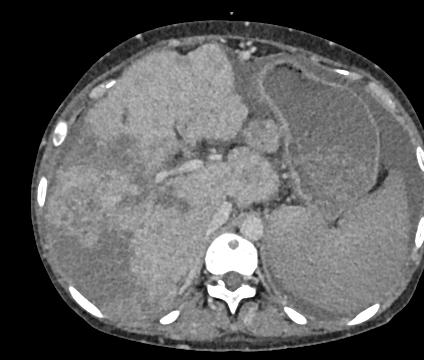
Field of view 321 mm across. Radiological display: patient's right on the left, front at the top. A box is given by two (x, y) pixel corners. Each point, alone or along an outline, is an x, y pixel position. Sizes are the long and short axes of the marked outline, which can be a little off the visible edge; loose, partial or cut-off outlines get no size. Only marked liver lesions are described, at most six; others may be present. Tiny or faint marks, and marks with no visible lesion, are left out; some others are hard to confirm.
Portal venous CT of the liver, axial slice, abdominal window (level 50, width 400 HU).
Findings: One marked liver lesion appears as at least two separate parts on this slice. (1a) Large hypoattenuating part, in the right liver lobe, at (99, 255). (1b) 10 x 6 mm oval hypoattenuating part in the right hepatic lobe, toward the front, outline (125, 109) (128, 111) (128, 118) (125, 122) (123, 122) (121, 116). Part 1a is hypoattenuating to the liver parenchyma by about 40 HU (50 versus 90 HU). It is partially enhancing, ranging from about 30 to 85 HU. Its outline is notched, as when neighboring lesions touch.